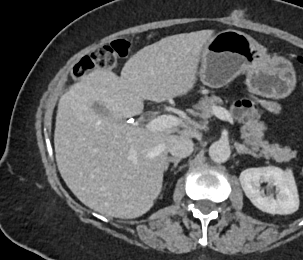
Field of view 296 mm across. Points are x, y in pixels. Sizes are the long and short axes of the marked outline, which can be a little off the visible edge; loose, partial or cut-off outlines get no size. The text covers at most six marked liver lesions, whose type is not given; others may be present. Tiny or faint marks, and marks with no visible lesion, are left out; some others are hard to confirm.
Portal venous abdominal CT, transverse slice, abdominal window (level 40, width 400 HU).
{"findings": "An ovoid hypoattenuating, poorly enhancing lesion is seen in the right lobe; it measures about 17 x 10 mm on this slice.", "appearance": "It is hypoattenuating to the liver parenchyma by about 60 HU (40 versus 100 HU).", "impression": "Ovoid hypoattenuating, poorly enhancing lesion, 1.7 cm, in the right lobe."}